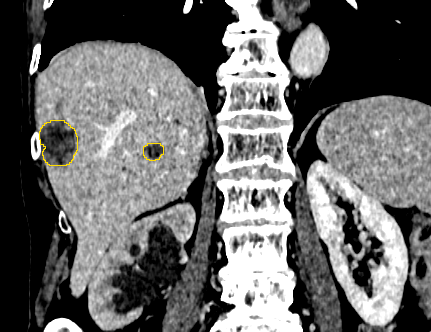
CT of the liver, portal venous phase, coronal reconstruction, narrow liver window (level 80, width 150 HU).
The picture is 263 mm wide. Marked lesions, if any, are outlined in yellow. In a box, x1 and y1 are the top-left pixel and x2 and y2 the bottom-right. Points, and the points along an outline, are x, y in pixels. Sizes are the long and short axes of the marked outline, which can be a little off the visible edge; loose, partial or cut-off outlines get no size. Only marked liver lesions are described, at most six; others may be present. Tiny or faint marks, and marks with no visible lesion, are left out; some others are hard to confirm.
{"findings": "Two focal liver lesions are marked on this plane. (1) 28 by 22 mm hypoattenuating, poorly enhancing lesion in the right hepatic lobe, at (60, 140). (2) Round hypoattenuating lesion, 12 by 10 mm, in the right liver lobe, at (153, 151).", "appearance": "Lesion 1's attenuation is about 35 HU; the adjacent liver is about 100 HU.", "impression": "Multiple liver lesions in the right lobe, up to 2.8 cm here."}